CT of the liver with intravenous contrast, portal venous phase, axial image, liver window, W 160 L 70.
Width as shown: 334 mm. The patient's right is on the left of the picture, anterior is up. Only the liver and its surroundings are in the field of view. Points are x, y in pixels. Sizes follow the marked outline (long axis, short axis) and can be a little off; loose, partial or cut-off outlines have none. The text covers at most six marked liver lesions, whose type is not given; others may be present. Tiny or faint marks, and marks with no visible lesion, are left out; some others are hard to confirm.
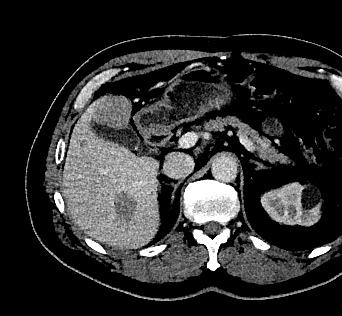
- Findings: This slice shows three marked liver lesions. (1) 38 by 32 mm round hypoattenuating mass in the right lobe, at (113, 111). (2) Oval hypoattenuating mass lesion, 30 by 23 mm, in the right lobe, at (125, 206). (3) 7 mm hypoattenuating lesion in the right liver lobe, at (83, 143). At this size, lesion 3 is too small to characterize.
- Appearance: Lesion 1's attenuation is about 65 HU; the adjacent liver is about 85 HU.
- Impression: Multiple liver lesions in the right lobe, up to 3.8 cm here. All are hypoattenuating to the liver.